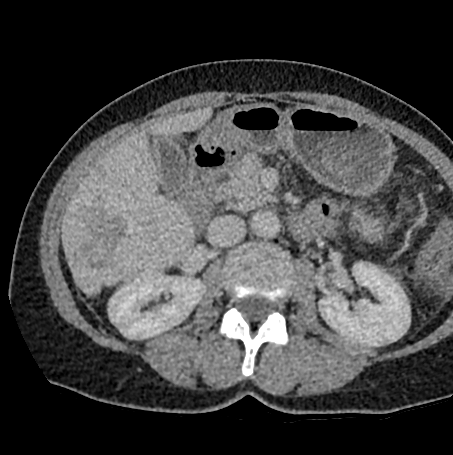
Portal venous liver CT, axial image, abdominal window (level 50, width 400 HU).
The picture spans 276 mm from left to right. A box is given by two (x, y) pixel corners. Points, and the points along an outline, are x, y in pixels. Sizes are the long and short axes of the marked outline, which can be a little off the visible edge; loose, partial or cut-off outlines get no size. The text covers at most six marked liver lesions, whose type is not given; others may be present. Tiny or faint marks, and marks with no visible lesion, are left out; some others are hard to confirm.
This slice shows a hypoattenuating lesion in the right lobe. It is larger on the slices above. It measures about 65 HU against about 95 HU in the liver around it. It lies at (104, 232).